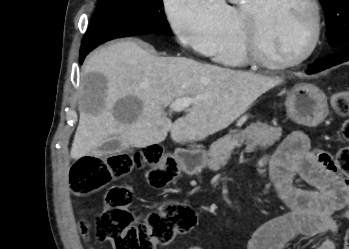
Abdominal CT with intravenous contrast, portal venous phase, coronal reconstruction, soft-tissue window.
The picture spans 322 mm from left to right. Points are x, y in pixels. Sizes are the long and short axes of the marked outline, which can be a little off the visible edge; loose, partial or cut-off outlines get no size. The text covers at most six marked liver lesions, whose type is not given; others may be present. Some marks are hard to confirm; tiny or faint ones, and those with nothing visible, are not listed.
On this image: This plane shows at least two marked areas that join into one lesion outside it. (1a) Oval hypoattenuating, poorly enhancing part, 4.1 x 3.0 cm, in the right liver lobe, at (92, 95). (1b) 3.1 x 2.6 cm rounded hypoattenuating part in the right lobe, at (126, 110). Part 1a is hypoattenuating to the liver parenchyma by about 60 HU (45 versus 105 HU).